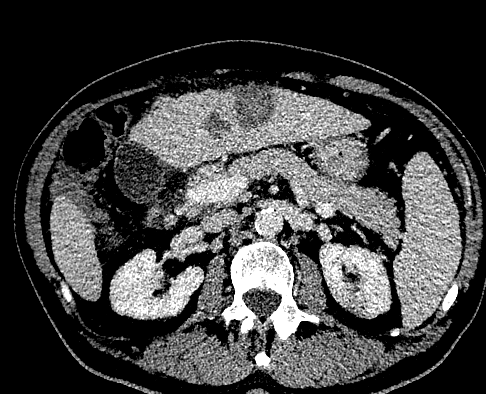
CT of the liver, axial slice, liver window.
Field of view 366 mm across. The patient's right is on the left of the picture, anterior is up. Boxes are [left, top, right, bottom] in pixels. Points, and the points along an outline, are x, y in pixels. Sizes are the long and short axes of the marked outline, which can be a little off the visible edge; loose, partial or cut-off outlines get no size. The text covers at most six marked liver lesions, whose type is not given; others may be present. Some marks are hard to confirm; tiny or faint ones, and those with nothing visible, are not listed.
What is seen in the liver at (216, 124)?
Rounded hypoattenuating lesion mostly in the left hepatic lobe. This slice passes near its lower end. It measures about 45 HU against about 80 HU in the liver around it.
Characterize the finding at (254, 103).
Round hypoattenuating lesion in the left liver lobe, subcapsular. This slice passes near its lower end. Its attenuation is about 45 HU; the adjacent liver is about 80 HU.